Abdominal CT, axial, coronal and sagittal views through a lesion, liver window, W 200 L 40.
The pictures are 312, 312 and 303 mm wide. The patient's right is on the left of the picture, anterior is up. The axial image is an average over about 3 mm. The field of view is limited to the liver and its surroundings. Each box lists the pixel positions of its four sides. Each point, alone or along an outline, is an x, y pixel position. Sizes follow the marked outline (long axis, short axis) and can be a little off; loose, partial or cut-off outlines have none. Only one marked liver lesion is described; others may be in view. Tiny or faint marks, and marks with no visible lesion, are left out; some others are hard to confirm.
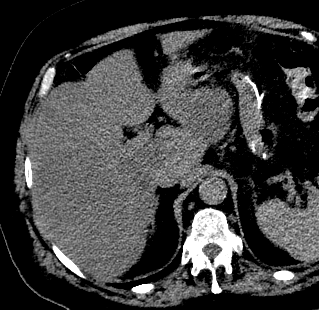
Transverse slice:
This slice shows a lesion in the left hepatic lobe, about 56 by 41 mm. Its outline runs through (215, 89) (225, 89) (230, 94) (231, 97) (231, 120) (226, 132) (221, 138) (212, 142) (206, 142) (193, 135) (190, 131) (190, 122) (192, 119) (191, 118) (191, 109) (195, 102) (202, 95).
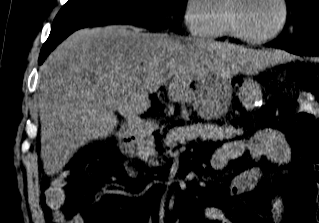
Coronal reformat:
It lies at (208, 95).
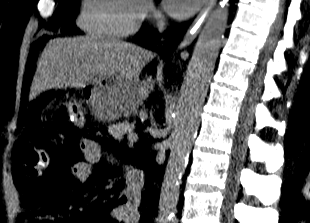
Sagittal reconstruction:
It lies at (114, 94).
Impression: Lesion in the left hepatic lobe.